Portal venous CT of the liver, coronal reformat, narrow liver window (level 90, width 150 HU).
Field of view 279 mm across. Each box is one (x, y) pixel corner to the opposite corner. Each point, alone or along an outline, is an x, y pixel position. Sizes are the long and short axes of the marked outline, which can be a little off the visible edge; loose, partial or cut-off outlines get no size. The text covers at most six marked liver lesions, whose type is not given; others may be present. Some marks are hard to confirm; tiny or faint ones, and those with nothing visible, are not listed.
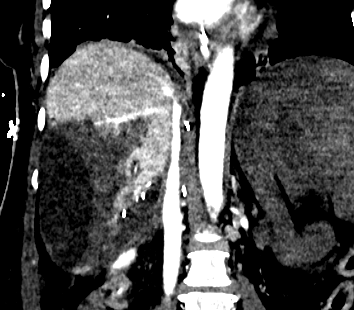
{"findings": "This plane shows two marked liver lesions. (1) Large hypoattenuating lesion, in the right hepatic lobe, subcapsular, at (84, 182). (2) Hypoattenuating lesion, in the right hepatic lobe, at (136, 127).", "appearance": "Lesion 1's attenuation is about 35 HU; the adjacent liver is about 115 HU. It is partially enhancing, ranging from about 15 to 70 HU.", "impression": "Two liver lesions in the right lobe on this plane."}